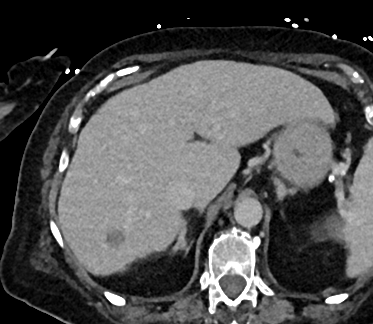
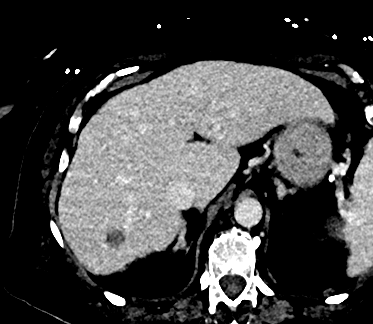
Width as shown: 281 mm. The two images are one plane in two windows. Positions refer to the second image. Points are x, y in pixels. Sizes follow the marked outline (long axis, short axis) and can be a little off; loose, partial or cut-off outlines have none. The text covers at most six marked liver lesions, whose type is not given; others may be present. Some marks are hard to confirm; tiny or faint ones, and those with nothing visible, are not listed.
CT abdomen, axial image, shown in an abdominal window and a narrow liver window.
On this image: There is a rounded hypoattenuating lesion in the right lobe, toward the back, measuring about 16 by 14 mm. It measures about 50 HU against about 95 HU in the liver around it.
Summary: Rounded hypoattenuating lesion in the right lobe, 1.6 cm on this slice.